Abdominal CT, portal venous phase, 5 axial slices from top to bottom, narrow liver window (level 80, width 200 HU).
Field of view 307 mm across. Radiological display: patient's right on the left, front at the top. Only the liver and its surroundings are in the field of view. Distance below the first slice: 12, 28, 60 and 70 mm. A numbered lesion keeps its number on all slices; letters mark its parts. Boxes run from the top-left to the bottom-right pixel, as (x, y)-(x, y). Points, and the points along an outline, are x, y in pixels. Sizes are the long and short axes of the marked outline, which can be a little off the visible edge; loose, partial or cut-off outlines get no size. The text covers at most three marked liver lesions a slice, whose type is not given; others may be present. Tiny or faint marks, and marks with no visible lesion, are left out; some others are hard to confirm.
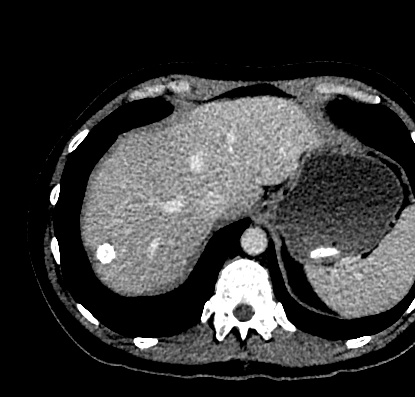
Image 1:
(1) There is a round markedly hyperattenuating lesion in the right lobe, toward the back, measuring about 14 x 13 mm. It contains markedly hyperattenuating material (over 300 HU) at (108, 247). Position: (96, 245)-(112, 262).
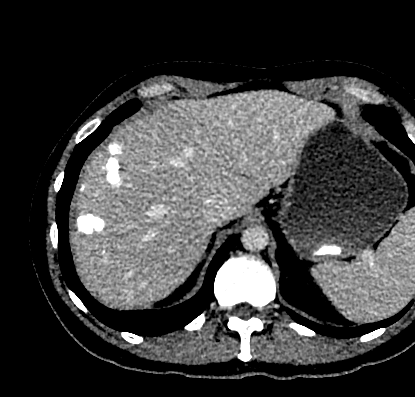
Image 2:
This slice shows three marked liver lesions. (2) Oval markedly hyperattenuating focal lesion, 21 x 15 mm, in the right lobe, within (76, 214)-(103, 233). (3) Ovoid markedly hyperattenuating lesion, 18 x 10 mm, in the right lobe, within (106, 159)-(119, 182). (4) Hyperattenuating lesion in the right lobe, toward the front, at (113, 148). A markedly hyperattenuating focus of over 300 HU lies within lesion 2 at (98, 224).
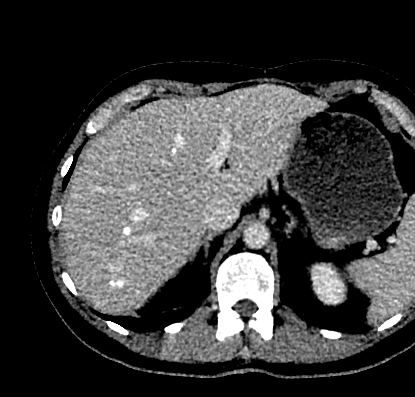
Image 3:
(5) A hyperattenuating lesion is seen in the right hepatic lobe, posteriorly. This slice passes near its upper end. Position: (116, 282).
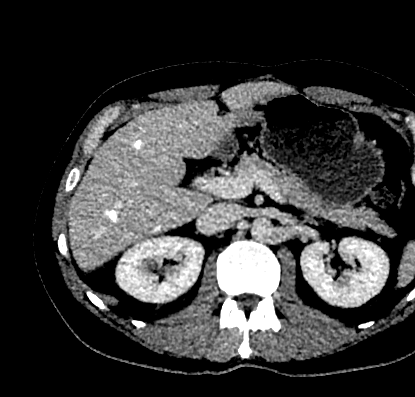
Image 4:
This slice shows two marked liver lesions. (6) 6 mm markedly hyperattenuating lesion in the right hepatic lobe, anteriorly, within (134, 140)-(141, 147). (7) Markedly hyperattenuating lesion, in the right liver lobe, at (112, 215). Lesion 6 is too small to characterize.
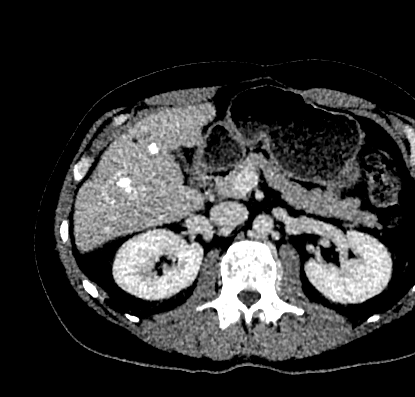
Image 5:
This slice shows three marked liver lesions. (8) Markedly hyperattenuating focal lesion, in the right liver lobe, at (124, 182). (9) Hypoattenuating lesion, 4 mm, in the right liver lobe, toward the front, within (132, 138)-(137, 142). (10) Hyperattenuating focal lesion, in the liver, at (153, 148). At this size, lesion 9 is too small to characterize.
Impression: These slices show ten marked liver lesions.